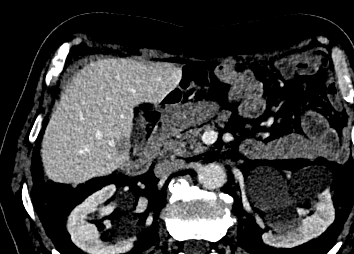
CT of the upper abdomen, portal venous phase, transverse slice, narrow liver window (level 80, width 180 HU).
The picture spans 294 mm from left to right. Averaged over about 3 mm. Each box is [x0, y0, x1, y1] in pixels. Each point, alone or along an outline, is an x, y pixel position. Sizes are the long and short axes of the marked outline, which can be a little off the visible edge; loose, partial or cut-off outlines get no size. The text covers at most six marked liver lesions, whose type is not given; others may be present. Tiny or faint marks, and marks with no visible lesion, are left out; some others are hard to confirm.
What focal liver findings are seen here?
There is a hypoattenuating focal lesion in the right hepatic lobe, measuring about 1.4 x 1.2 cm.
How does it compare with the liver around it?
Its attenuation is about 70 HU; the adjacent liver is about 100 HU.
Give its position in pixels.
Outline: 123,137 127,139 128,148 120,153 116,150 115,144 116,141.